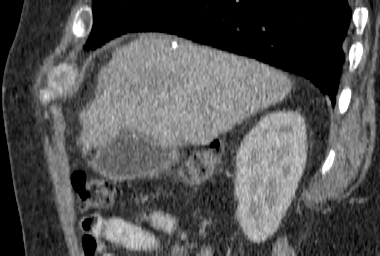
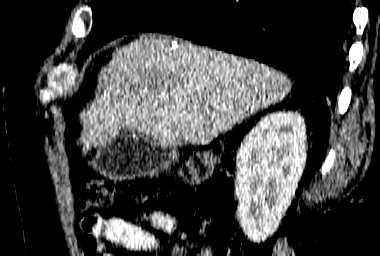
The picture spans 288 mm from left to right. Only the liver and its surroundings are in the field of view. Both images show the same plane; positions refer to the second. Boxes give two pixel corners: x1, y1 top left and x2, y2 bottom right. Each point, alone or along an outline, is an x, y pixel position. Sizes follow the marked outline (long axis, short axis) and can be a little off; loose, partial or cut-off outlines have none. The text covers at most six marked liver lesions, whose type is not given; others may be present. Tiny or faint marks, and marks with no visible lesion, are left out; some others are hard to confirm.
CT of the upper abdomen with intravenous contrast, portal venous phase, sagittal reformatted image, soft-tissue window, then liver window.
This plane shows a slightly hypoattenuating focal lesion in the right hepatic lobe. It measures about 60 HU against about 75 HU in the liver around it. Position: (159, 79).